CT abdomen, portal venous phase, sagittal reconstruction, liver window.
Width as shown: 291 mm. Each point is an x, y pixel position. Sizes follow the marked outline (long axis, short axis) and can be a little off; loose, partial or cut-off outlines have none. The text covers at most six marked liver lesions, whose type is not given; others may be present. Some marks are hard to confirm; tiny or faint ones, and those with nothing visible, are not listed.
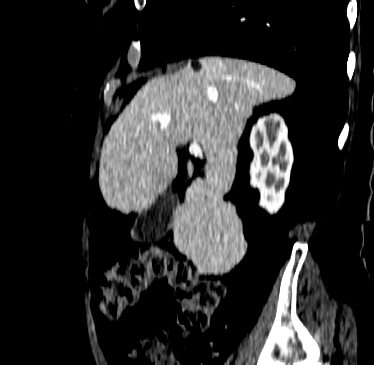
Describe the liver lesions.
There is a hypoattenuating lesion in the right liver lobe, abutting the liver capsule, measuring about 1.0 x 0.8 cm.
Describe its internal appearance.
It measures about 15 HU against about 130 HU in the liver around it. It is well defined.
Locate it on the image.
Position: (196, 66).